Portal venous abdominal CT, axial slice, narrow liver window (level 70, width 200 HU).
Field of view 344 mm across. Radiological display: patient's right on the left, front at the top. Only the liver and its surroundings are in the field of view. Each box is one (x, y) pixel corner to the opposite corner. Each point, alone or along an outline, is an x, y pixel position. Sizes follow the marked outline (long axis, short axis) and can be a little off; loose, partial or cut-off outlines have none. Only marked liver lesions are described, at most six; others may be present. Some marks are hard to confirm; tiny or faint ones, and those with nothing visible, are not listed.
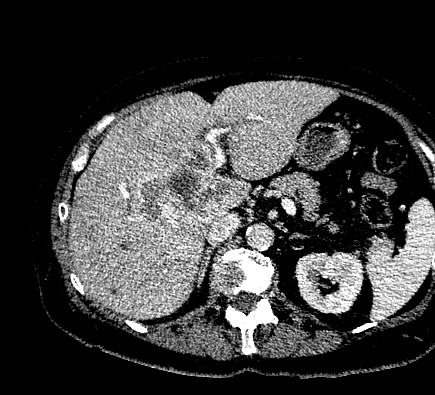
On this image: Two focal liver lesions are marked on this slice. (1) Large hypoattenuating lesion, in the liver, at (188, 185). This slice passes near its lower end. (2) Hypoattenuating lesion, 0.5 cm, in the right liver lobe, posteriorly, within (111, 289) to (116, 294). At this size, lesion 2 is too small to characterize. Lesion 1 measures about 65 HU against about 100 HU in the liver around it. It is partially enhancing, ranging from about 20 to 110 HU. It could be a cluster of lesions or two adjacent lesions that have merged.
Impression: Two liver lesions on this slice.